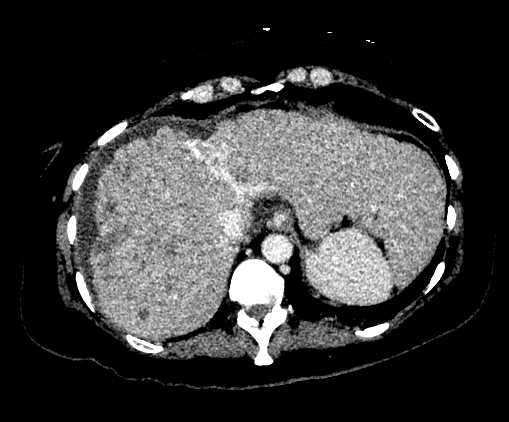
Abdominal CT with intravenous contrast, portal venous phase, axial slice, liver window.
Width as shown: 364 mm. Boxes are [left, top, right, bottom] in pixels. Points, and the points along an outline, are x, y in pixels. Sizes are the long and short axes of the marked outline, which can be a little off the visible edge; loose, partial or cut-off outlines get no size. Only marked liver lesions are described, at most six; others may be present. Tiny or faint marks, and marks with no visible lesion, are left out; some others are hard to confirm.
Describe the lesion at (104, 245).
Poorly enhancing, hypoattenuating focal lesion in the right lobe. It measures about 50 HU against about 85 HU in the liver around it.
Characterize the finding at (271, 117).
Hypoattenuating lesion in the left liver lobe. It is larger on the slices below.
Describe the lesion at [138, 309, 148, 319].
Hypoattenuating lesion in the right hepatic lobe, toward the back, about 0.8 cm. At this size it is too small to characterize.